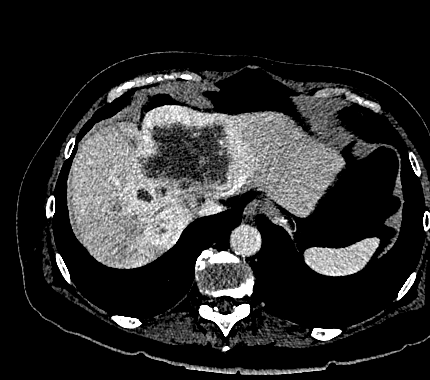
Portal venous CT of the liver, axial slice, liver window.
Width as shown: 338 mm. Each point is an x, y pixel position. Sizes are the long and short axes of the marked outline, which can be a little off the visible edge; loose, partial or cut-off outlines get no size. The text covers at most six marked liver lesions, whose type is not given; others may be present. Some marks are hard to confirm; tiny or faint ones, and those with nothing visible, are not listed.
On this image: This slice shows two marked areas that join into one lesion outside it. (1a) 10.0 x 8.6 cm part with heterogeneous enhancement in the liver, at (186, 155). (1b) Faintly hyperattenuating part, mainly in the right lobe, subcapsular, at (166, 229). Part 1a is partially enhancing, ranging from about 20 to 145 HU.